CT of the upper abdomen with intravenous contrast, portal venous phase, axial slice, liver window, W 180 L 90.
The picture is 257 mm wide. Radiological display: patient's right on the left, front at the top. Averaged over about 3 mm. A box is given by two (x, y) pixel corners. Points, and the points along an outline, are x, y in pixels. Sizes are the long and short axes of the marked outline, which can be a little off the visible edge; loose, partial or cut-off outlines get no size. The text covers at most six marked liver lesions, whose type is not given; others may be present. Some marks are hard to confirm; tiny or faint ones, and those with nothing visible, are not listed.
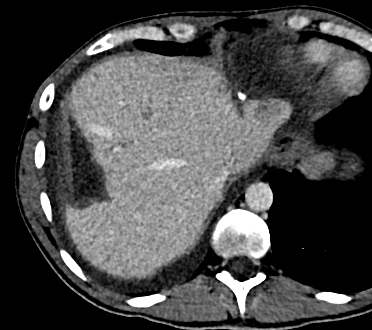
Findings: Two focal liver lesions are marked on this slice. (1) 1.7 x 1.1 cm ovoid mildly hypoattenuating lesion in the left lobe, within (256, 103)-(279, 119). (2) 0.7 cm hypoattenuating focal lesion in the liver, within (142, 109)-(151, 118). At this size, lesion 2 is too small to characterize. Lesion 1 is hypoattenuating to the liver parenchyma by about 15 HU (85 versus 100 HU).
IMPRESSION: Two liver lesions, the largest 1.7 cm on this slice.